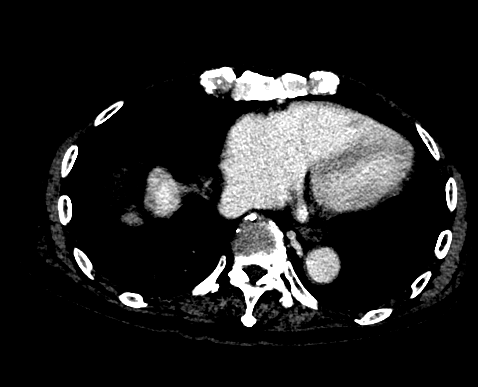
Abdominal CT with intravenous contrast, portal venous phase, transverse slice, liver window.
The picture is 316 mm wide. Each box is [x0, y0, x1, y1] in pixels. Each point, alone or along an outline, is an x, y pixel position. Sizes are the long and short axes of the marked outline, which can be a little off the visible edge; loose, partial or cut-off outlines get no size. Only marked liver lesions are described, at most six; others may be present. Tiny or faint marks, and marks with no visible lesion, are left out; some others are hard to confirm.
A lesion is seen in the right lobe. This slice passes near its upper end. Location on the image: (166, 186).